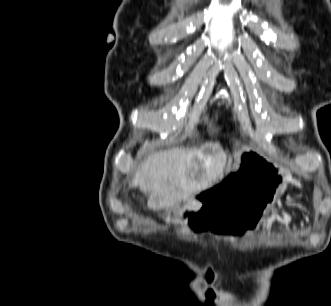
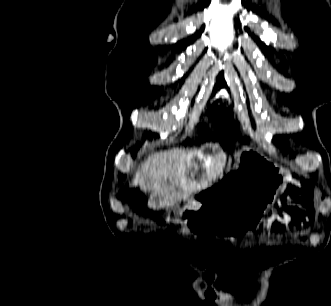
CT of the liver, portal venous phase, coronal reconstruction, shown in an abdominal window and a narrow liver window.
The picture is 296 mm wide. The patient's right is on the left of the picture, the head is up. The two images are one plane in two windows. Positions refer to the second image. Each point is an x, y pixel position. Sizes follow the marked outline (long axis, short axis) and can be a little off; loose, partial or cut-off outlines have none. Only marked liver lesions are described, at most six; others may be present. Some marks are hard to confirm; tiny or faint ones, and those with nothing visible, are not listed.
Two focal liver lesions are marked on this plane. (1) Hypoattenuating focal lesion, 22 by 16 mm, in the left liver lobe, at (197, 171). (2) Hypoattenuating lesion in the left lobe, subcapsular, at (210, 148). Lesion 1 measures about 75 HU against about 115 HU in the liver around it.